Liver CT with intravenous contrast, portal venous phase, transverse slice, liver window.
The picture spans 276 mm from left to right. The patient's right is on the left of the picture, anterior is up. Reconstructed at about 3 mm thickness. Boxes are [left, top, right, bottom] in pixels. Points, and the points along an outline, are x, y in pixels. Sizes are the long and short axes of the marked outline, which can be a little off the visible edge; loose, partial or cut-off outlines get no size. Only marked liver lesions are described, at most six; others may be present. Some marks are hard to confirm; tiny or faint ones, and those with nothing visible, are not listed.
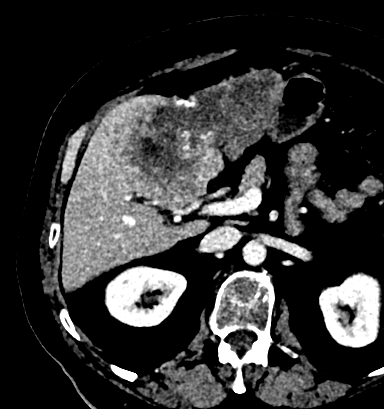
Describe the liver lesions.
This slice shows a large lobulated hypoattenuating mass lesion mostly in the left hepatic lobe.
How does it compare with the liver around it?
It measures about 55 HU against about 90 HU in the liver around it. It enhances only in part, measuring from about 30 to 90 HU. It could be a cluster of lesions or two adjacent lesions that have merged.
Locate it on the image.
It lies at (165, 145).